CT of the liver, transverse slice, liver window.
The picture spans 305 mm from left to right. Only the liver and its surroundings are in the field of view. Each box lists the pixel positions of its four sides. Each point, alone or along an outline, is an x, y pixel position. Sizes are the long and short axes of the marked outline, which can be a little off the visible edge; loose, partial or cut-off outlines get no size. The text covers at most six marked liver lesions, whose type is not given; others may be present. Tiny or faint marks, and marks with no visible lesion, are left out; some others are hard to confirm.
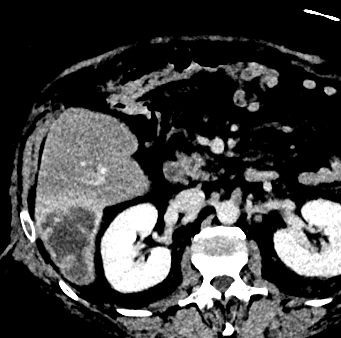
- Findings: Hypoattenuating lesion in the right hepatic lobe, about 6.8 x 5.0 cm.
- Appearance: It measures about 25 HU against about 80 HU in the liver around it. Its attenuation is heterogeneous, from about 5 to 70 HU.
- Position: left=41, top=207, right=95, bottom=281.
- Impression: Hypoattenuating lesion in the right hepatic lobe, 6.8 cm on this slice.